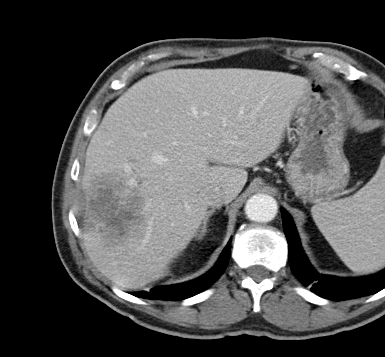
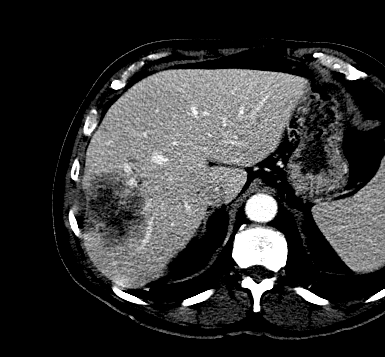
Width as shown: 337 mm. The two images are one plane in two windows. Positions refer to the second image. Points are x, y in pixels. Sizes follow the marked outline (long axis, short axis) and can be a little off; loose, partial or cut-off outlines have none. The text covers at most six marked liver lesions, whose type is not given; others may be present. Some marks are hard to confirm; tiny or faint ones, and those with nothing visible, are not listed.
CT abdomen, axial image, soft-tissue window, then liver window.
{"findings": "Hypoattenuating mass lesion in the right hepatic lobe, about 6.5 x 5.4 cm.", "appearance": "It measures about 60 HU against about 110 HU in the liver around it.", "impression": "Hypoattenuating mass lesion in the right hepatic lobe, up to 6.5 cm here."}